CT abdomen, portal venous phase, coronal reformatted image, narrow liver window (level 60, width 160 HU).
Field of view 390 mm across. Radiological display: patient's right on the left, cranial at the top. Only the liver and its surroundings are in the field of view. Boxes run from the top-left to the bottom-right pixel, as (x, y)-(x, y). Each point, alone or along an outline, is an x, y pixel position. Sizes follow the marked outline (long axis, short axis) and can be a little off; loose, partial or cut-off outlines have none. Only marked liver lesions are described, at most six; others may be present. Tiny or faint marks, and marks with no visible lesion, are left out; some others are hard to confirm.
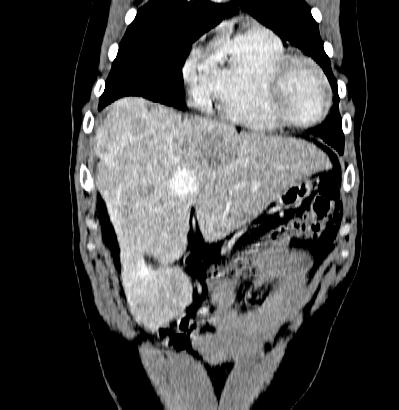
{"findings": "At least two marked liver lesions are seen on this plane. (1) Large lobulated heterogeneously enhancing mass in the left lobe, at (200, 145). (2) Lobulated faintly hypoattenuating lesion, in the liver, at (130, 196).", "appearance": "Lesion 1's values run from about 65 to 135 HU. It could be a cluster of lesions or two adjacent lesions that have merged.", "impression": "Multiple liver lesions."}